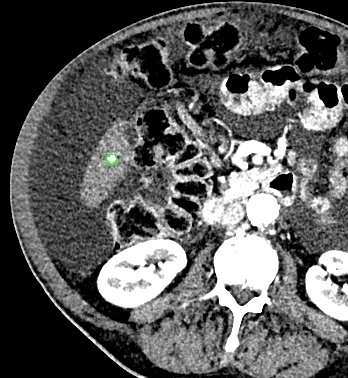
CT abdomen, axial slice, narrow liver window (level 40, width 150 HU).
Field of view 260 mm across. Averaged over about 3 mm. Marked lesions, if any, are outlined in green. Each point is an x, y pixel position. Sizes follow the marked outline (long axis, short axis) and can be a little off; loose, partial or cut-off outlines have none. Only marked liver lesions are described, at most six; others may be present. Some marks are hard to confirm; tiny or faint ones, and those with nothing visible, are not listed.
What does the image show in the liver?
This slice shows a hyperattenuating focal lesion in the right liver lobe, about 8 mm. It is too small to characterize.